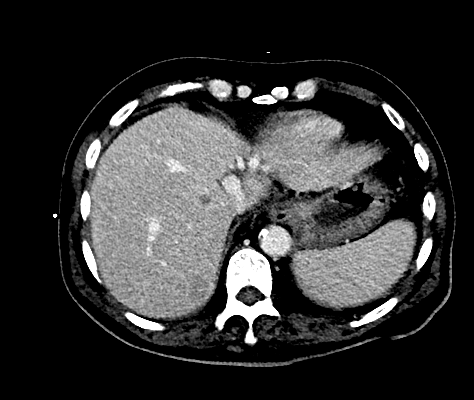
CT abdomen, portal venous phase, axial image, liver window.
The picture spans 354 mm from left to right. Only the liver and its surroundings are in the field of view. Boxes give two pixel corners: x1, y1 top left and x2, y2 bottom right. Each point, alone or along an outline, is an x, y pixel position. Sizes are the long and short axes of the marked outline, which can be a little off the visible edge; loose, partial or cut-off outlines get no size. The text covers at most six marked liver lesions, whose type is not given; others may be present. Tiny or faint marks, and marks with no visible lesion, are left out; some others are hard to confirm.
- Findings: A hypoattenuating focal lesion is seen in the liver; it measures about 0.8 x 0.6 cm on this slice. It is too small to characterize.
- Position: It lies within x1=200 y1=196 x2=209 y2=203.
- Impression: Hypoattenuating focal lesion, 8 mm, in the liver.